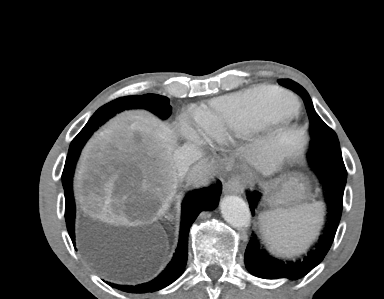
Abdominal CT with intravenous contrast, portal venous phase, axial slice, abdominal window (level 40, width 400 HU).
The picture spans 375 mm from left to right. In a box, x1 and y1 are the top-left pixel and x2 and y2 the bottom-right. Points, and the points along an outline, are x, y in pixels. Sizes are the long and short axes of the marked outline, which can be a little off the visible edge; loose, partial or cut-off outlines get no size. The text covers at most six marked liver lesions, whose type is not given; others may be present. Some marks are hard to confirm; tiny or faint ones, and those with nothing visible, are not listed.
- Findings: There is a large hypoattenuating mass mainly in the right lobe.
- Appearance: It is hypoattenuating to the liver parenchyma by about 40 HU (50 versus 90 HU). It enhances only in part, measuring from about 25 to 85 HU.
- Position: (134, 176).
- Impression: Large hypoattenuating mass mainly in the right lobe on this slice.